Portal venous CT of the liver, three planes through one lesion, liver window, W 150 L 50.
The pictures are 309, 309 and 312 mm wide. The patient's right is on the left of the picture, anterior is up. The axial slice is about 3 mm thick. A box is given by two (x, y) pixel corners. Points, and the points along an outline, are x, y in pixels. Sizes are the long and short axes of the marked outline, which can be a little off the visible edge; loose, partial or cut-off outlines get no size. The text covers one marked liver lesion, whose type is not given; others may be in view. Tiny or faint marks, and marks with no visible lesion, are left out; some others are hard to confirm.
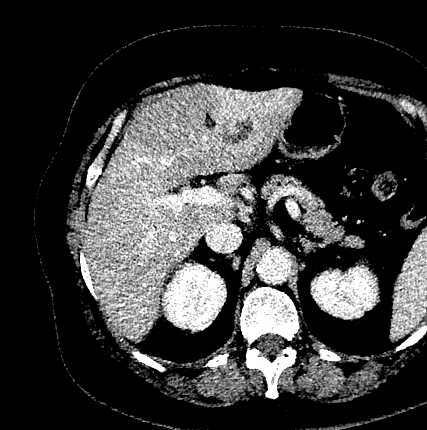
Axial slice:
There is a hypoattenuating focal lesion in the left liver lobe, measuring about 24 x 18 mm. It measures about 45 HU against about 80 HU in the liver around it. It enhances only in part, measuring from about 15 to 90 HU. Outline: (241, 119) (247, 119) (251, 123) (251, 132) (247, 138) (234, 143) (224, 141) (222, 137) (223, 125) (230, 121).
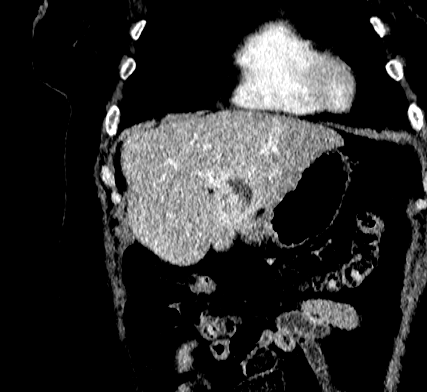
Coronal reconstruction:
Position: (238, 194).
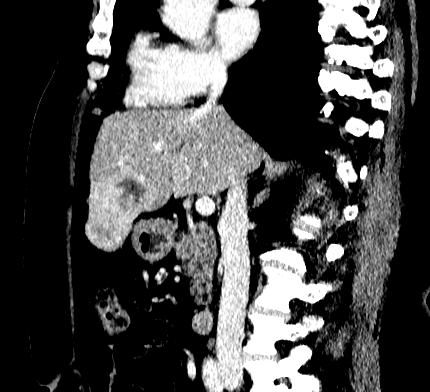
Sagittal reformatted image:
24 x 19 mm. Its edge follows (124, 178) (134, 179) (143, 188) (142, 196) (137, 205) (128, 210) (122, 209) (119, 203) (120, 189) (117, 185).
IMPRESSION: Hypoattenuating focal lesion in the left liver lobe.